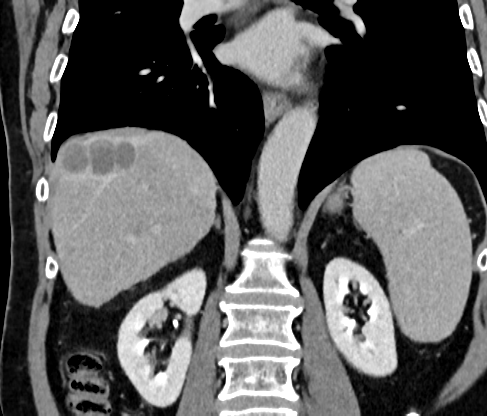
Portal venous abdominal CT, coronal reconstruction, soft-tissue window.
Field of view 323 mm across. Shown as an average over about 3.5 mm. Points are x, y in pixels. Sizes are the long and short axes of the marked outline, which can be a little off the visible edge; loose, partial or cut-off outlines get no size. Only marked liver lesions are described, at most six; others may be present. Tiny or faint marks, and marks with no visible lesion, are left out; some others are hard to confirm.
FINDINGS: There is a poorly enhancing, hypoattenuating mass lesion in the right lobe, measuring about 5.0 x 2.4 cm. Its attenuation is about 50 HU; the adjacent liver is about 95 HU.
Impression: Poorly enhancing, hypoattenuating mass lesion in the right lobe, up to 5.0 cm here.